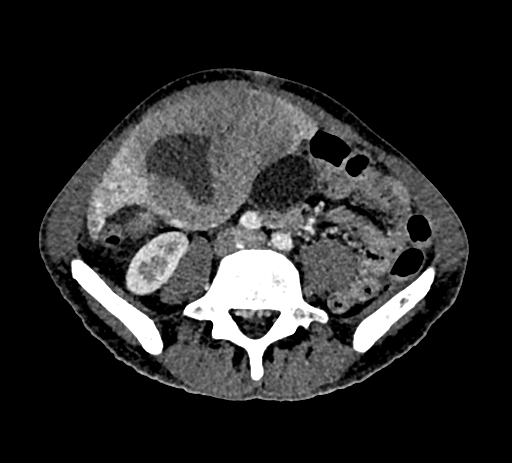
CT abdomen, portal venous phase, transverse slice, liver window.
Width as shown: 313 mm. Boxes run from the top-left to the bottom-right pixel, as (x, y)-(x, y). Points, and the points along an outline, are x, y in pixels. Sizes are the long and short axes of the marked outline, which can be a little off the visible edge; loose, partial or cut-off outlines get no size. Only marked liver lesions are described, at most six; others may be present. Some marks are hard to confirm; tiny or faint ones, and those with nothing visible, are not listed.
- Findings: A hypoattenuating lesion is seen in the liver; it measures about 104 x 74 mm on this slice.
- Appearance: Its attenuation is about 75 HU; the adjacent liver is about 105 HU. It enhances only in part, measuring from about 30 to 95 HU.
- Position: (225, 93) (256, 94) (274, 102) (294, 126) (292, 145) (284, 153) (258, 167) (238, 201) (219, 217) (207, 222) (178, 219) (167, 213) (158, 202) (155, 180) (137, 171) (130, 162) (129, 140) (139, 127) (159, 112) (193, 101) (210, 101).
- Impression: Hypoattenuating lesion, 10.4 cm, in the liver.